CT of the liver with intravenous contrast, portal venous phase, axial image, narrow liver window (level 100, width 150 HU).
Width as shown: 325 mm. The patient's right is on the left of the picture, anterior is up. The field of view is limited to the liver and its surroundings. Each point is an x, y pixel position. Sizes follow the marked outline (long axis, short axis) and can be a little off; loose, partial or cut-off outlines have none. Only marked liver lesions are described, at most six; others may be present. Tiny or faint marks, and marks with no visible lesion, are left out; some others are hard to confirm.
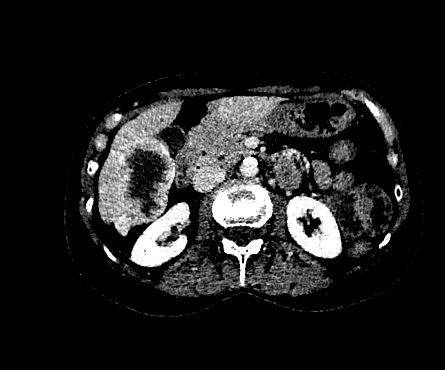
Ovoid hypoattenuating mass lesion in the right liver lobe, about 54 by 36 mm. Its attenuation is about 50 HU; the adjacent liver is about 120 HU. It enhances only in part.